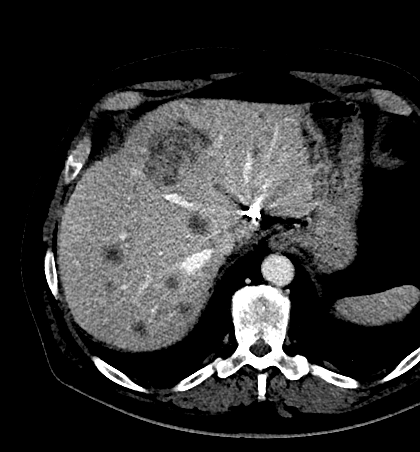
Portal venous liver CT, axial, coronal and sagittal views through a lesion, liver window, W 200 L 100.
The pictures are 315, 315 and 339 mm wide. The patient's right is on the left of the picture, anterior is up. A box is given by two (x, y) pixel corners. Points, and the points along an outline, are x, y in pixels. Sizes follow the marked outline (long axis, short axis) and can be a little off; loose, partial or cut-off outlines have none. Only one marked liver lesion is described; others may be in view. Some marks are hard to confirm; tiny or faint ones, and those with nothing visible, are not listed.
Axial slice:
This slice shows a rounded hypoattenuating lesion in the liver, about 17 x 15 mm. Its attenuation is about 60 HU; the adjacent liver is about 120 HU. Its edge follows (196, 213) (205, 218) (208, 222) (207, 229) (202, 234) (192, 232) (188, 226) (188, 220) (190, 216).
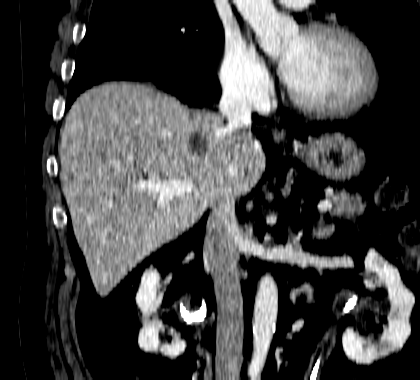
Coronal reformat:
19 x 16 mm. Its outline runs through (191, 132) (203, 132) (203, 135) (206, 136) (206, 139) (208, 140) (206, 151) (203, 151) (202, 155) (195, 155) (194, 151) (189, 151) (188, 140).
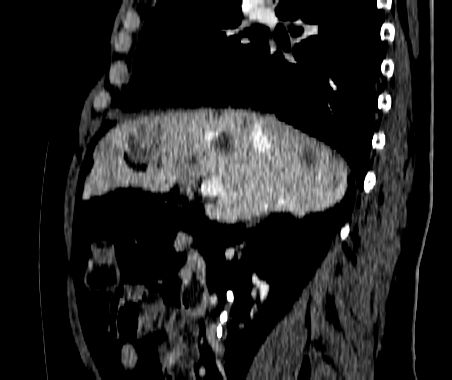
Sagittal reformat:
18 x 15 mm. Its outline runs through (219, 132) (230, 132) (230, 135) (232, 136) (232, 151) (228, 151) (227, 155) (222, 155) (222, 152) (216, 151) (216, 148) (214, 147) (213, 140) (216, 139) (216, 136) (219, 135).
IMPRESSION: The lesion spans 16 mm transverse, 16 mm anteroposterior and 18 mm craniocaudal, volume about 2.2 mL.